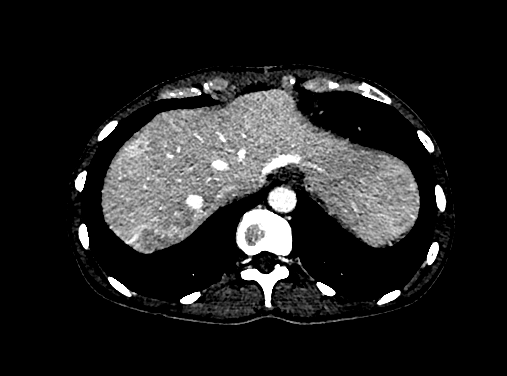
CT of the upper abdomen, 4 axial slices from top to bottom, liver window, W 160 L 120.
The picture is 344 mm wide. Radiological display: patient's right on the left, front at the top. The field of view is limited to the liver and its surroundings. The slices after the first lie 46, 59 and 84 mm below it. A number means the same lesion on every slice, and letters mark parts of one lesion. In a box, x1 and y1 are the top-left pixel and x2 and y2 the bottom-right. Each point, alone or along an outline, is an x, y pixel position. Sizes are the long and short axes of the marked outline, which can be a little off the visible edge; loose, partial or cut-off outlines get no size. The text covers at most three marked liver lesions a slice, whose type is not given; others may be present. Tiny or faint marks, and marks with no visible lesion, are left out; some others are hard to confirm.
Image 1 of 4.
(1) Lobulated hypoattenuating lesion in the right lobe, posteriorly, abutting the liver capsule. It measures about 120 HU against about 140 HU in the liver around it. It may consist of adjoining lesions. Location on the image: (151, 236).
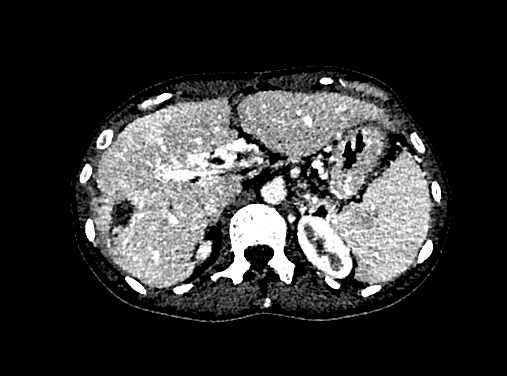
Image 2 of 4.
(2) Hypoattenuating lesion in the right lobe, about 20 by 16 mm. It is hypoattenuating to the liver parenchyma by about 95 HU (60 versus 155 HU). It is well circumscribed. Its bounding box is x1=111 y1=199 x2=135 y2=227.
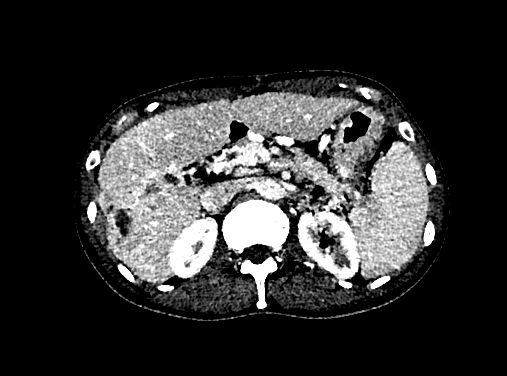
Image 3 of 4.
This slice shows at least two marked liver lesions. (2) Hypoattenuating focal lesion in the right liver lobe, at (123, 221). (3) Hypoattenuating lesion in the right hepatic lobe, at (151, 188). It is larger on the slices below. Lesion 2 measures about 80 HU against about 155 HU in the liver around it. Its margin is well defined.
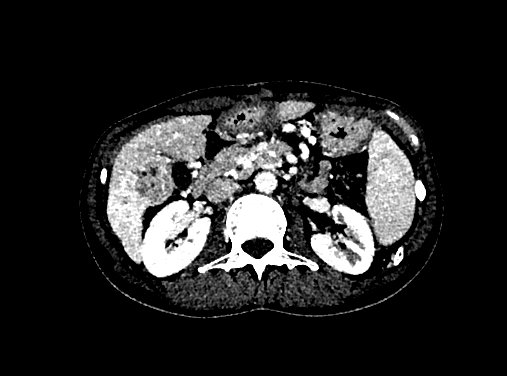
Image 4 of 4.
(3) This slice shows a hypoattenuating lesion in the right hepatic lobe. It measures about 125 HU against about 155 HU in the liver around it. Location on the image: (151, 188).
Summary: These slices show three marked liver lesions in the right lobe.